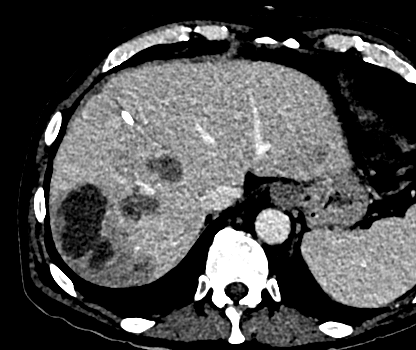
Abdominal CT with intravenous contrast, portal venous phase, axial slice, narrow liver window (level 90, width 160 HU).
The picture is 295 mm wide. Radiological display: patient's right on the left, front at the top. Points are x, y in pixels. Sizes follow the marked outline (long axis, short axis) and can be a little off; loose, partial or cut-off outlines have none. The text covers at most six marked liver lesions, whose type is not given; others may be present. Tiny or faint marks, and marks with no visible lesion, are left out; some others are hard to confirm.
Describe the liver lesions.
There are four marked areas on this slice; they are parts of two liver lesions. (1a) Large hypoattenuating part, in the right lobe, at (85, 236). (1b) 29 by 24 mm poorly enhancing, hypoattenuating part in the right liver lobe, at (138, 203). (1c) 28 by 18 mm ovoid poorly enhancing, hypoattenuating part in the liver, at (167, 168). (2) Hypoattenuating focal lesion, 10 by 10 mm, in the left hepatic lobe, at (320, 153).
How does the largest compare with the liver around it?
Part 1a's attenuation is about 35 HU; the adjacent liver is about 105 HU. It is partially enhancing, ranging from about 15 to 90 HU.